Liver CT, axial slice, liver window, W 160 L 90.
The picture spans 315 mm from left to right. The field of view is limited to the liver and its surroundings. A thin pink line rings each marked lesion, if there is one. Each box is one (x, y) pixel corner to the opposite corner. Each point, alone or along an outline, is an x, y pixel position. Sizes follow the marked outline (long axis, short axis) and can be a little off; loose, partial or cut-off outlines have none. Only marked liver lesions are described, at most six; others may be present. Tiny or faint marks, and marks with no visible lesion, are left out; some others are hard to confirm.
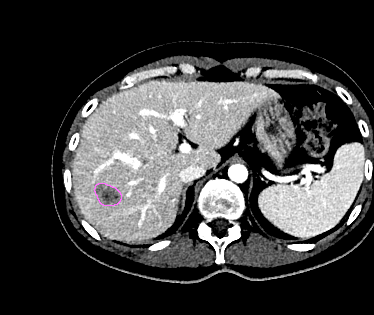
On this image: Ovoid hypoattenuating lesion in the right lobe, about 23 x 16 mm. It is hypoattenuating to the liver parenchyma by about 45 HU (75 versus 120 HU).
IMPRESSION: Ovoid hypoattenuating lesion, 2.3 cm, in the right lobe.